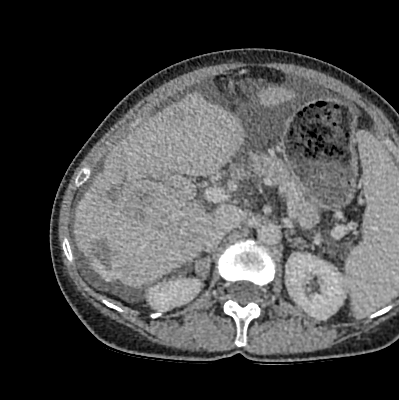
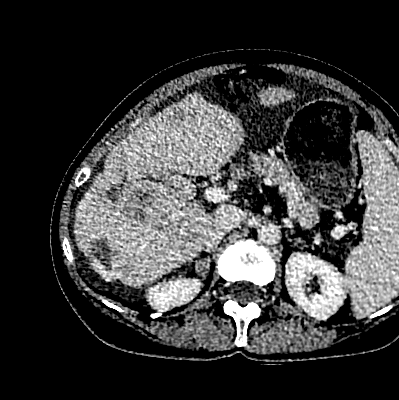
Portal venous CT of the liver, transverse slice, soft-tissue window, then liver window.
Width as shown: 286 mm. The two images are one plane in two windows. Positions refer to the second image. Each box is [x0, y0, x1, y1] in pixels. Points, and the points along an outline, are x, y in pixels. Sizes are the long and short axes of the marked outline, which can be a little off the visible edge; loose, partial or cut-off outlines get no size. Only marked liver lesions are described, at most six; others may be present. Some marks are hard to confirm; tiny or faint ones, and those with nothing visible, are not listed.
On this image: This slice shows two marked liver lesions. (1) Hypoattenuating mass lesion, in the right hepatic lobe, at (138, 204). It is larger on the slices above. (2) Poorly enhancing, hypoattenuating focal lesion, 2.3 x 1.4 cm, in the right liver lobe, within [91, 239, 113, 269]. Lesion 1 measures about 70 HU against about 90 HU in the liver around it. It is partially enhancing, ranging from about 35 to 95 HU.
Impression: Two liver lesions in the right lobe on this slice.